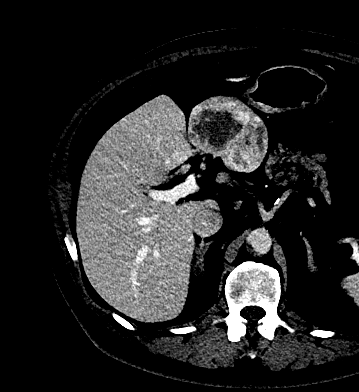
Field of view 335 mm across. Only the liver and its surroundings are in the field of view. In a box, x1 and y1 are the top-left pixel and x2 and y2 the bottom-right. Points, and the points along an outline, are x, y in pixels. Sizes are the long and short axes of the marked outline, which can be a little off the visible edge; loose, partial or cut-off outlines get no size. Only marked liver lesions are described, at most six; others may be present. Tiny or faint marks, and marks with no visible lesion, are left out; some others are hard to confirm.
CT abdomen, portal venous phase, axial slice, narrow liver window (level 110, width 160 HU).
- Findings: Large lobulated hypoattenuating mass lesion mostly in the left hepatic lobe, subcapsular.
- Appearance: Its attenuation is about 70 HU; the adjacent liver is about 120 HU. It shows heterogeneous contrast enhancement, from about 40 to 130 HU. Its outline is notched, as when neighboring lesions touch.
- Position: (217, 129).
- Impression: Large lobulated hypoattenuating mass lesion mostly in the left hepatic lobe.